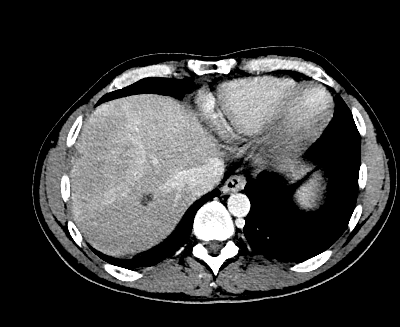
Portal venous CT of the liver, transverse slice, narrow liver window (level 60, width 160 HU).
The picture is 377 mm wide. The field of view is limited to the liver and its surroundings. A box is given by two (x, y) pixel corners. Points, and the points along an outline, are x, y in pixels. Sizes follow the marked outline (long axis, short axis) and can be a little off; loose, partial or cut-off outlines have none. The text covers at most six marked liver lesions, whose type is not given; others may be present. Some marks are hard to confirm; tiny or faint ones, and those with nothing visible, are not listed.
- Findings: Hypoattenuating lesion in the right lobe, about 13 by 10 mm.
- Appearance: It is hypoattenuating to the liver parenchyma by about 40 HU (35 versus 75 HU).
- Position: Its bounding box is (141, 194)-(152, 205).
- Impression: Hypoattenuating lesion in the right lobe, 1.3 cm on this slice.